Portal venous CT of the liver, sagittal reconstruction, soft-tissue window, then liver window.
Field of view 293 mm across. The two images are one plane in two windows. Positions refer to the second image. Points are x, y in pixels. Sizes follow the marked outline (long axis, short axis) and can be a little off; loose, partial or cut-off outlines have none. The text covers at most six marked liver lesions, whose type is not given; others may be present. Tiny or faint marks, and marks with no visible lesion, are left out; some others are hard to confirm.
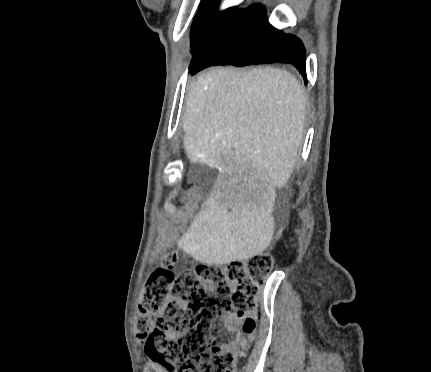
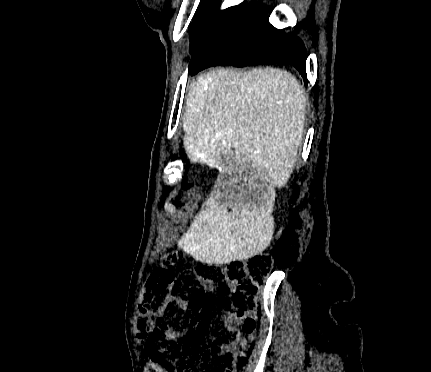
Hypoattenuating lesion in the right lobe. It is hypoattenuating to the liver parenchyma by about 25 HU (85 versus 110 HU). It lies at (240, 180).